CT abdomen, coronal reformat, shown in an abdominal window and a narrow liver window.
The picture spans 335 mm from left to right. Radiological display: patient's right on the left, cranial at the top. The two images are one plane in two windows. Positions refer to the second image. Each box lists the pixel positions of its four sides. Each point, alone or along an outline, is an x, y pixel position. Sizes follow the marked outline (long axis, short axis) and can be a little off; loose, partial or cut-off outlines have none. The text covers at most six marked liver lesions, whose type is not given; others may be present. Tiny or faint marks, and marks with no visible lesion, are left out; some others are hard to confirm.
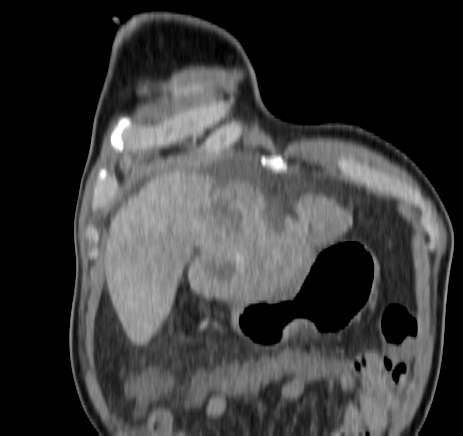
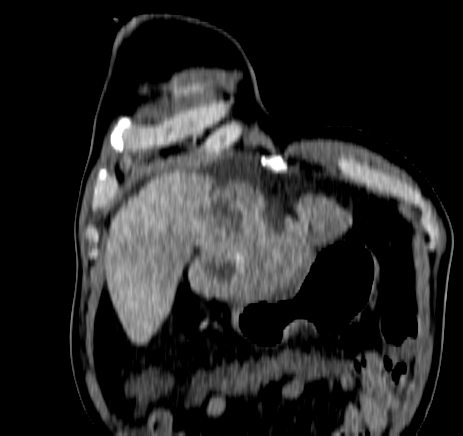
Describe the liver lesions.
Three marked liver lesions are seen on this plane. (1) Large lobulated mildly hypoattenuating mass, in the left hepatic lobe, at (223, 219). (2) Hypoattenuating lesion, in the left liver lobe, at (276, 220). This plane passes near its edge. (3) Hypoattenuating lesion in the left liver lobe, at (311, 232).
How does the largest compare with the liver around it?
Lesion 1 measures about 55 HU against about 70 HU in the liver around it. Its attenuation is heterogeneous, from about 25 to 80 HU. It may consist of adjoining lesions.